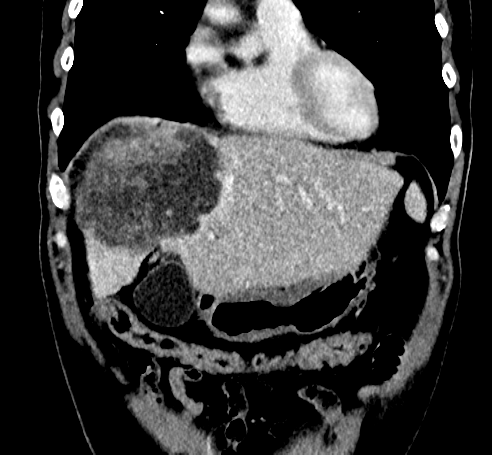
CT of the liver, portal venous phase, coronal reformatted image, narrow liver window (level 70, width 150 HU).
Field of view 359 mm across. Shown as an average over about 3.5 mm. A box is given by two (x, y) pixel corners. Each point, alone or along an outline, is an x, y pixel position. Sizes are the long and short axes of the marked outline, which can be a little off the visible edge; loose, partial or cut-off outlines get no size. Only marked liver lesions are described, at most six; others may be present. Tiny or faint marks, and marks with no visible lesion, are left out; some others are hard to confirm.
- Findings: Large hypoattenuating lesion mostly in the right hepatic lobe.
- Appearance: It measures about 40 HU against about 95 HU in the liver around it. It enhances only in part, measuring from about 20 to 70 HU.
- Position: It lies at (172, 180).
- Impression: Large hypoattenuating lesion mostly in the right hepatic lobe on this plane.